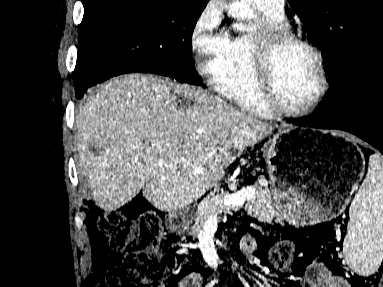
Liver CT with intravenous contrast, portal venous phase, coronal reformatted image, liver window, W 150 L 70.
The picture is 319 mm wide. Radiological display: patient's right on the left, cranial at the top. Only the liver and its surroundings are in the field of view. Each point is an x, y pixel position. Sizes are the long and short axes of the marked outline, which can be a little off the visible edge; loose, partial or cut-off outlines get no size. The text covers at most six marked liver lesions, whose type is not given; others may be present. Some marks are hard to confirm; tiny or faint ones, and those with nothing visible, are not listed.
Three focal liver lesions are marked on this plane. (1) Hypoattenuating, poorly enhancing focal lesion, 1.6 x 1.3 cm, in the liver, at (183, 102). (2) 1.1 x 1.0 cm rounded poorly enhancing, hypoattenuating focal lesion in the right lobe, at (94, 150). (3) 0.6 cm hypoattenuating lesion in the liver, at (233, 152). At this size, lesion 3 is too small to characterize. Lesion 1's attenuation is about 55 HU; the adjacent liver is about 90 HU.